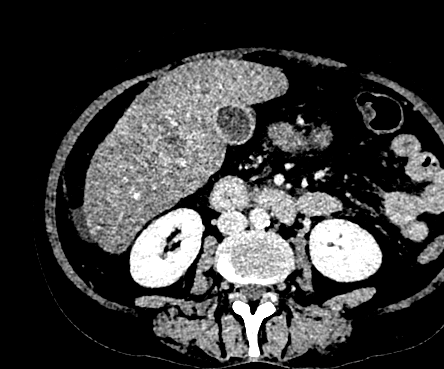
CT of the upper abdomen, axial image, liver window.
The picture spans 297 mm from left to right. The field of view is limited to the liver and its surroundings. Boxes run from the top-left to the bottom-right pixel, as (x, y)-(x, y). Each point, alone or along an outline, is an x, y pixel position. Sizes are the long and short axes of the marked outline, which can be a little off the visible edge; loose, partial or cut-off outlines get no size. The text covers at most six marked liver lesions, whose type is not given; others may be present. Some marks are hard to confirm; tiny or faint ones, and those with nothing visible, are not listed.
Description: This slice shows at least two marked areas that join into one lesion outside it. (1a) Part in the liver, at (148, 125). It is larger on the slices above. (1b) Mildly hypoattenuating part in the liver, at (147, 100). This slice passes near its lower end.